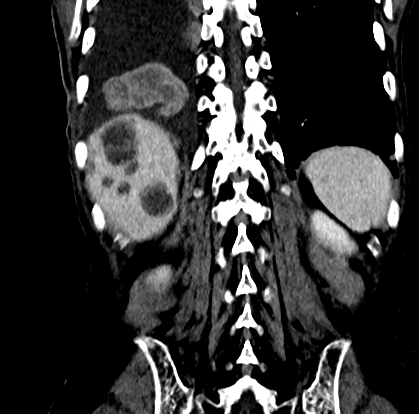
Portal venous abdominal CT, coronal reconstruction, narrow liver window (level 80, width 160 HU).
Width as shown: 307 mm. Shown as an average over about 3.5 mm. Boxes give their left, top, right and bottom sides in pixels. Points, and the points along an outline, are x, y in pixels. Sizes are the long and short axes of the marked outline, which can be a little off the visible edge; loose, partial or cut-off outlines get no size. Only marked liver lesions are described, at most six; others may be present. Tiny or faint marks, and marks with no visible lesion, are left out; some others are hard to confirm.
- Findings: This plane shows at least four marked areas, which belong to at least two liver lesions. (1a) 42 by 27 mm hypoattenuating, poorly enhancing part in the right hepatic lobe, within left=101, top=120, right=138, bottom=175. (1b) 27 by 25 mm round hypoattenuating, poorly enhancing part in the right lobe, within left=140, top=180, right=172, bottom=215. (1c) 10 by 9 mm poorly enhancing, hypoattenuating part in the right liver lobe, within left=117, top=182, right=130, bottom=193. (2) 9 mm hypoattenuating lesion in the right hepatic lobe, within left=102, top=176, right=113, bottom=187.
- Appearance: Part 1a is hypoattenuating to the liver parenchyma by about 60 HU (40 versus 100 HU).
- Impression: Multiple liver lesions in the right lobe, up to 4.2 cm here. All are hypoattenuating to the liver.